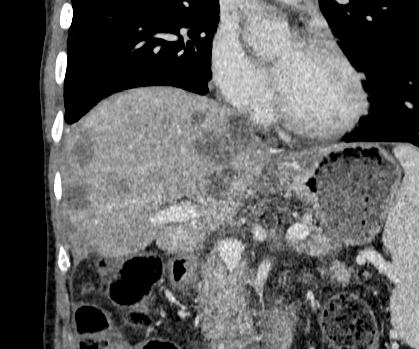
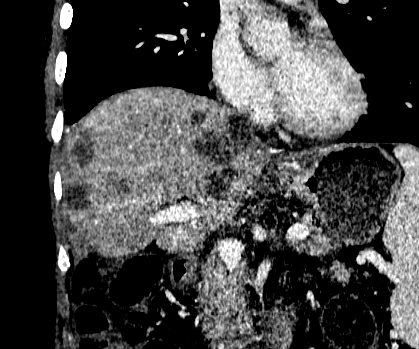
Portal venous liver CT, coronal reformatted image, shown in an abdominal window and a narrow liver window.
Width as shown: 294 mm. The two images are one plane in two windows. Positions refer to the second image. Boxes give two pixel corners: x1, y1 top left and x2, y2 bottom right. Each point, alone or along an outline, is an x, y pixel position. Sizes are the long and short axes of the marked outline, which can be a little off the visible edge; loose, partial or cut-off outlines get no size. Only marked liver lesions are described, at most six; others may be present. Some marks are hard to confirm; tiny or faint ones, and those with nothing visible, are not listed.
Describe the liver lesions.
Five marked liver lesions are seen on this plane. (1) Large hypoattenuating lesion, in the liver, at (220, 148). (2) Ovoid hypoattenuating, poorly enhancing lesion, 26 by 18 mm, in the right lobe, within x1=70 y1=130 x2=94 y2=166. (3) Hypoattenuating, poorly enhancing focal lesion, 21 by 20 mm, in the right hepatic lobe, within x1=63 y1=185 x2=90 y2=210. (4) Rounded hypoattenuating lesion, 11 by 10 mm, in the liver, within x1=191 y1=111 x2=204 y2=125. (5) Poorly enhancing, hypoattenuating lesion in the right hepatic lobe, at (123, 186). Only its margin lies in this plane.
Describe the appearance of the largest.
Lesion 1 measures about 40 HU against about 95 HU in the liver around it. It enhances only in part, measuring from about 10 to 85 HU. It may consist of adjoining lesions.